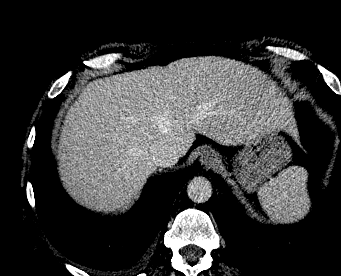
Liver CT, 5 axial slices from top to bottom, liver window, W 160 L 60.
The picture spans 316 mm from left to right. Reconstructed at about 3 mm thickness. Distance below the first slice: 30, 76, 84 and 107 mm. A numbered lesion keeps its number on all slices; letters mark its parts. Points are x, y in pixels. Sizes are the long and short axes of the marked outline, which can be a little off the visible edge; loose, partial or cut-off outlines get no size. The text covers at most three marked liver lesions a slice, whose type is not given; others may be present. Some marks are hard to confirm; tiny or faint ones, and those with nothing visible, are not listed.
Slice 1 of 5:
No focal liver lesion is marked on this slice.
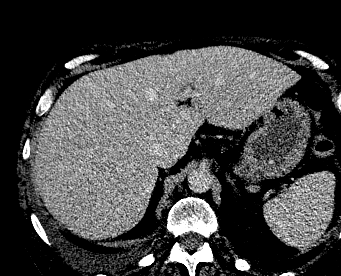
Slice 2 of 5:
No liver lesion is outlined on this slice.
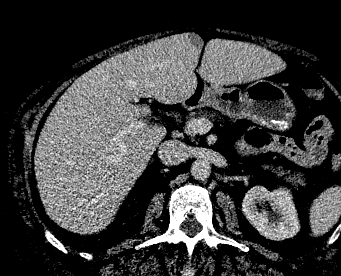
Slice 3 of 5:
(1) There is a hypoattenuating focal lesion in the left hepatic lobe, measuring about 12 by 9 mm. Its attenuation is about 45 HU; the adjacent liver is about 70 HU. Position: (195, 40).
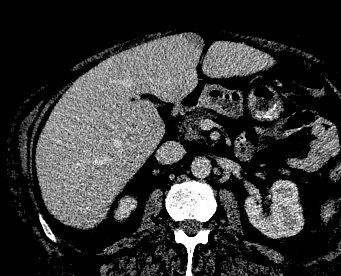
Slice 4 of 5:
(1) There is a hypoattenuating focal lesion in the left hepatic lobe, abutting the liver capsule. It measures about 45 HU against about 65 HU in the liver around it. Position: (191, 37).
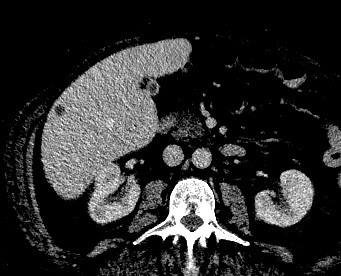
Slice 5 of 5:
(2) This slice shows a hypoattenuating lesion in the right lobe, about 10 by 10 mm. It is hypoattenuating to the liver parenchyma by about 55 HU (15 versus 70 HU). It is well circumscribed. It lies at (59, 110).
Impression: Two liver lesions are marked in the scan in both lobes.